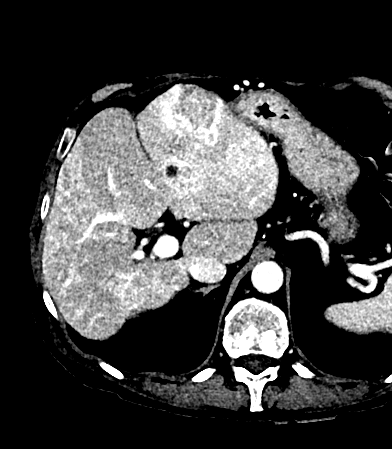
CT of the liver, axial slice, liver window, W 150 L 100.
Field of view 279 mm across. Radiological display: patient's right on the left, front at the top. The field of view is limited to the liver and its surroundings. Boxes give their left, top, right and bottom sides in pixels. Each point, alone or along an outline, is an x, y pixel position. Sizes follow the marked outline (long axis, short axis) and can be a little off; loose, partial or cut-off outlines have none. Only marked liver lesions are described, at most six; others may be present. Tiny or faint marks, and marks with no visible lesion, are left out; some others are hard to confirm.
FINDINGS: This slice shows two marked liver lesions. (1) 36 by 26 mm oval mass lesion in the left hepatic lobe, subcapsular, within left=173, top=85, right=219, bottom=125. (2) Rounded hypoattenuating lesion, in the liver, at (171, 171). This slice passes near its upper end. Lesion 1's attenuation is heterogeneous, from about 105 to 160 HU.
Conclusion: Multiple liver lesions, up to 3.6 cm here.